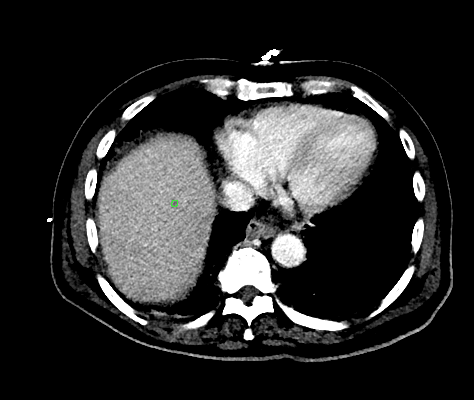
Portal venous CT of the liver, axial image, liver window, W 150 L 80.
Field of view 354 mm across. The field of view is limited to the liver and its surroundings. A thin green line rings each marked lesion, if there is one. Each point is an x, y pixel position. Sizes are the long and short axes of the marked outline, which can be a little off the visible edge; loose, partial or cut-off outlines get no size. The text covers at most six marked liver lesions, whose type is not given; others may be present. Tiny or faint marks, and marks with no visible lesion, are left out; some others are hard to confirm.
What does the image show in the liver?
There is a hypoattenuating lesion in the right hepatic lobe, measuring about 0.4 cm. At this size it is too small to characterize.